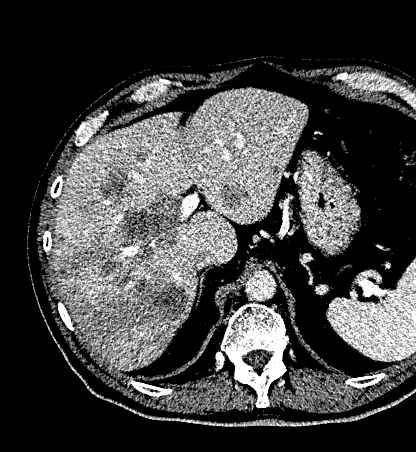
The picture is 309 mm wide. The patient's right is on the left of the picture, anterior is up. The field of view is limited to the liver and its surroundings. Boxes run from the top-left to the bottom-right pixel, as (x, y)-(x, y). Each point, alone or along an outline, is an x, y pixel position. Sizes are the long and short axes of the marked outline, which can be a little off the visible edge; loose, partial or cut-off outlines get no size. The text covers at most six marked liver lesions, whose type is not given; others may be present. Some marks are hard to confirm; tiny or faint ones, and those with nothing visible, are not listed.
Portal venous CT of the liver, axial slice, liver window, W 150 L 70.
FINDINGS: This slice shows eight marked areas, which belong to five liver lesions. (1a) Hypoattenuating, poorly enhancing part, 50 x 42 mm, mainly in the right lobe, outline (159, 194) (168, 195) (176, 201) (179, 206) (180, 224) (177, 229) (175, 242) (173, 244) (162, 246) (154, 245) (152, 247) (151, 253) (143, 257) (140, 255) (139, 245) (127, 239) (122, 226) (123, 219) (125, 214) (129, 211) (145, 209). (1b) Poorly enhancing, hypoattenuating part, 42 x 25 mm, in the right lobe, posteriorly, outline (162, 275) (166, 275) (173, 282) (181, 287) (185, 291) (188, 298) (184, 312) (175, 319) (168, 318) (160, 313) (144, 299) (135, 287) (137, 282) (140, 280) (154, 283) (157, 282). (1c) Poorly enhancing, hypoattenuating part, 23 x 18 mm, in the right lobe, outline (114, 169) (119, 169) (126, 174) (128, 179) (126, 193) (121, 197) (106, 197) (103, 194) (101, 187) (106, 182) (108, 173). (2) Hypoattenuating focal lesion, 20 x 18 mm, in the left lobe, outline (225, 185) (236, 186) (246, 193) (246, 196) (235, 208) (228, 208) (224, 205) (221, 189). (1d) Hypoattenuating part in the right hepatic lobe, at (110, 267). (3) Hypoattenuating lesion, in the liver, at (139, 156). This slice passes near its upper end. Part 1a's attenuation is about 60 HU; the adjacent liver is about 95 HU.
Impression: Multiple liver lesions in both lobes, up to 5.0 cm here. All are hypoattenuating to the liver.